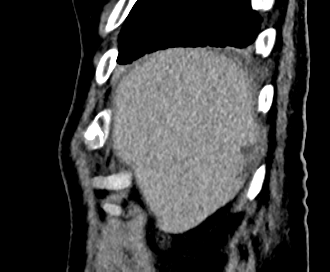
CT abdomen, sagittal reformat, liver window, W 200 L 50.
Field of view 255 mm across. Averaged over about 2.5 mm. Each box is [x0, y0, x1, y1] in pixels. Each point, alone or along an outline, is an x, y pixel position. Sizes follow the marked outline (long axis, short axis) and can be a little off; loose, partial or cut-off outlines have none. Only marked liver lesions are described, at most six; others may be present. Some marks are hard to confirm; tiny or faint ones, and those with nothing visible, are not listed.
- Findings: A hypoattenuating lesion is seen in the right lobe, posteriorly; it measures about 12 x 10 mm on this plane.
- Appearance: It measures about 20 HU against about 60 HU in the liver around it.
- Position: 244,145 253,145 255,149 254,154 245,157 240,152 241,147.
- Impression: Hypoattenuating lesion in the right lobe, up to 1.2 cm here.